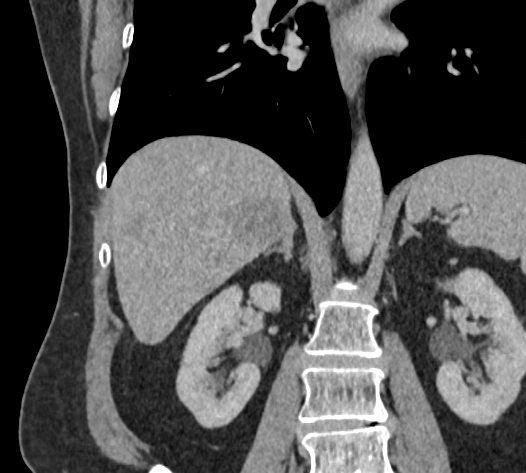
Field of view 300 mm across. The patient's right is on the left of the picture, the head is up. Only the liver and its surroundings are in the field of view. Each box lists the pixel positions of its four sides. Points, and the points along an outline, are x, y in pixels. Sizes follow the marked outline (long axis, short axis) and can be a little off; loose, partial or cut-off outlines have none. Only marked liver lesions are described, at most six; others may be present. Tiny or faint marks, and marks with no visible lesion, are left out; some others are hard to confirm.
CT abdomen, portal venous phase, coronal reconstruction, soft-tissue window.
At least three marked liver lesions are seen on this plane. (1) 40 x 31 mm hypoattenuating lesion mainly in the right lobe, outline (252, 195) (270, 196) (281, 202) (287, 210) (290, 221) (287, 234) (282, 239) (276, 243) (263, 246) (262, 248) (255, 248) (254, 246) (240, 243) (221, 218) (221, 214) (226, 207) (233, 205) (244, 196). (2) 13 x 12 mm rounded hypoattenuating lesion in the right hepatic lobe, outline (135, 217) (141, 219) (143, 224) (142, 236) (138, 239) (125, 236) (123, 232) (125, 224). (3) Hypoattenuating lesion, in the right lobe, at (220, 257). This plane passes near its edge. Lesion 1's attenuation is about 55 HU; the adjacent liver is about 80 HU.